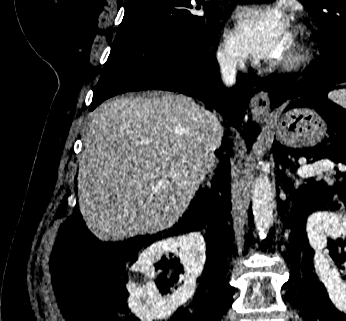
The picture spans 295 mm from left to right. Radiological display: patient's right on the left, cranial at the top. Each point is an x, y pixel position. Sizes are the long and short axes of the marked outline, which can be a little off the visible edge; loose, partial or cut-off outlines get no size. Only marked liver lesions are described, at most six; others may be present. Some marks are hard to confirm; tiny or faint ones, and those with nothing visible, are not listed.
Abdominal CT, portal venous phase, coronal reconstruction, liver window, W 200 L 80.
Description: No marked lesion here. The liver measures about 95 HU.